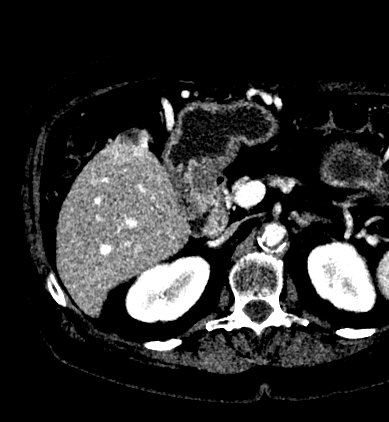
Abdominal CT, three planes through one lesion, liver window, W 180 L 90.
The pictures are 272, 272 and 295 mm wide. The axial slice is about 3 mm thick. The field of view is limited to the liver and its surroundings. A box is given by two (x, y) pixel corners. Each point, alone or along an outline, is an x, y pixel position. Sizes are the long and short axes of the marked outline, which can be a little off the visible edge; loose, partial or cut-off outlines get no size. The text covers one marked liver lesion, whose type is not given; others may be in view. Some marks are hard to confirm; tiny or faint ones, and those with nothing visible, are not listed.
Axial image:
Hypoattenuating lesion in the right liver lobe, anteriorly, subcapsular. Its attenuation is about 50 HU; the adjacent liver is about 120 HU. Location on the image: (132, 137).
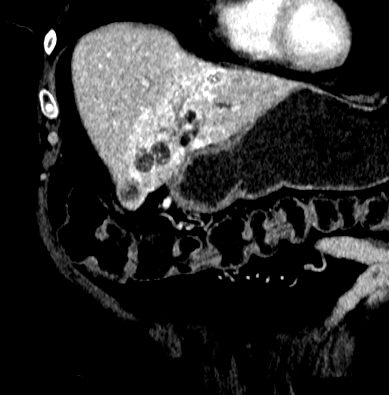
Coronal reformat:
1.5 x 1.4 cm. Outline: (130, 180) (133, 180) (138, 184) (140, 194) (138, 198) (135, 199) (123, 199) (120, 195) (121, 189) (124, 184).
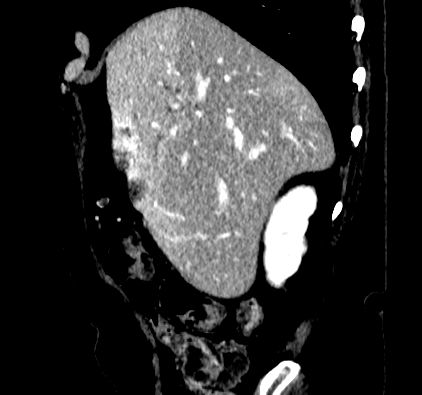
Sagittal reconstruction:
1.4 x 1.2 cm. Outline: (133, 180) (140, 180) (144, 184) (144, 192) (140, 199) (133, 199) (129, 194) (129, 186).
Conclusion: Hypoattenuating lesion in the right liver lobe.